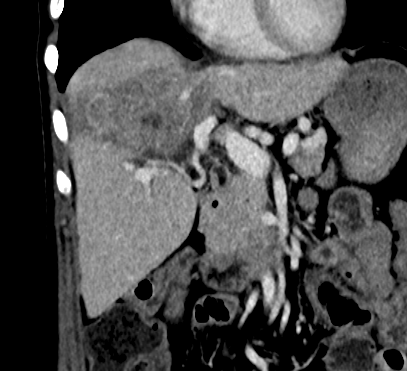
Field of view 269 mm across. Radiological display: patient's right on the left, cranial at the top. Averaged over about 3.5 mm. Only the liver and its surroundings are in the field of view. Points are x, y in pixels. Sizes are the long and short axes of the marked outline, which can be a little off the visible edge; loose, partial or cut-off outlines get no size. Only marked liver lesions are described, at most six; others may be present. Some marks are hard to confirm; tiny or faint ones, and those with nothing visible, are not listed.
Portal venous liver CT, coronal reformatted image, narrow liver window (level 90, width 200 HU).
- Findings: Oval hypoattenuating mass lesion mainly in the right lobe, about 96 x 58 mm.
- Appearance: It is hypoattenuating to the liver parenchyma by about 25 HU (75 versus 100 HU).
- Impression: Oval hypoattenuating mass lesion, 9.6 cm, mainly in the right lobe.